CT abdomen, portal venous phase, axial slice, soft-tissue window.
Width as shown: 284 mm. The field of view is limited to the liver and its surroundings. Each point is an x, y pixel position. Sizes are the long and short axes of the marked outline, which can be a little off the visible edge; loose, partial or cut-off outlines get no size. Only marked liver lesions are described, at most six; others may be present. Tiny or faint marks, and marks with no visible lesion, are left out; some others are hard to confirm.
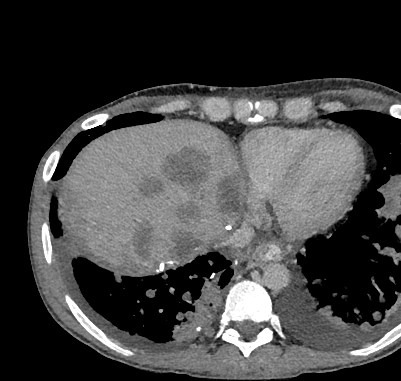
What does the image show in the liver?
This slice shows at least four marked areas that join into one lesion outside it. (1a) Hypoattenuating, poorly enhancing part, 5.5 x 4.8 cm overall, in the liver, at (189, 168). (1b) Hypoattenuating, poorly enhancing part, in the liver, at (229, 192). (1c) 2.5 x 2.1 cm hypoattenuating part mainly in the right lobe, at (183, 244). (1d) 2.6 x 1.9 cm ovoid poorly enhancing, hypoattenuating part in the right lobe, toward the back, at (145, 241).
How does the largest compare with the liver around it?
Part 1a's attenuation is about 45 HU; the adjacent liver is about 80 HU. It may consist of adjoining lesions.